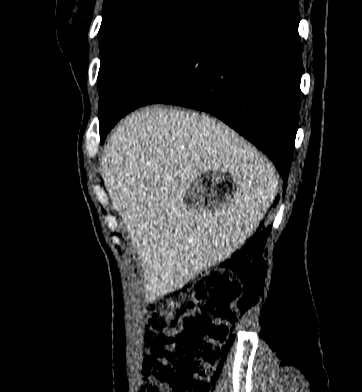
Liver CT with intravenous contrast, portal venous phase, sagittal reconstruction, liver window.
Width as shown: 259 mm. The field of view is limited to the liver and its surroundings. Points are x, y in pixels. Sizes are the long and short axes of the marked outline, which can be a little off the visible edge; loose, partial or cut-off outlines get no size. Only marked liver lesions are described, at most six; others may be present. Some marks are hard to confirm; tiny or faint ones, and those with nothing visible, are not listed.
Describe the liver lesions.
There is a hypoattenuating mass lesion in the right liver lobe, measuring about 39 x 31 mm.
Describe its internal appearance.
It measures about 60 HU against about 100 HU in the liver around it. It enhances only in part, measuring from about 20 to 80 HU.